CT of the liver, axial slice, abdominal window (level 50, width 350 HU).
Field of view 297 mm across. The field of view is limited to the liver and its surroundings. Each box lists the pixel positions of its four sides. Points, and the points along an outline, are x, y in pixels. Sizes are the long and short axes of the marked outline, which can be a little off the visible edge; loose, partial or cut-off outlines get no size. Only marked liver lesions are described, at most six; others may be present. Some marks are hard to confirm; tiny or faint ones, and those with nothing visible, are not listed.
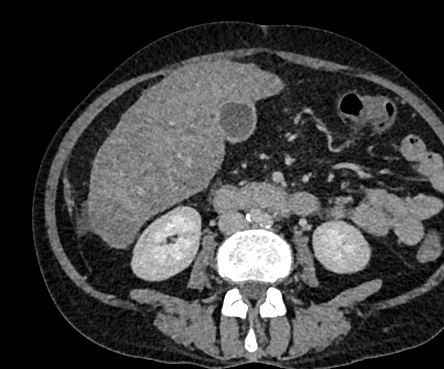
Description: There is a hypoattenuating mass in the right liver lobe, subcapsular. This slice passes near its lower end. It measures about 35 HU against about 60 HU in the liver around it. Position: (116, 224).
IMPRESSION: Hypoattenuating mass in the right liver lobe.